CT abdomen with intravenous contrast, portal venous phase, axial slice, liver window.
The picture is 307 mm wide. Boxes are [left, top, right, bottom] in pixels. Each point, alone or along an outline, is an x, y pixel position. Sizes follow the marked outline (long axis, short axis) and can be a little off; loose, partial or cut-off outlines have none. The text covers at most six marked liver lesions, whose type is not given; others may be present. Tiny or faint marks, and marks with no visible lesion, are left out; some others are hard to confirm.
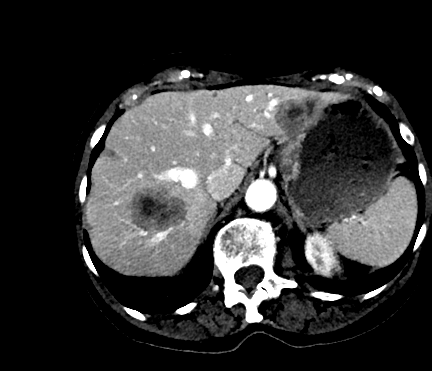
Findings: Two focal liver lesions are marked on this slice. (1) Hypoattenuating mass, 40 x 33 mm, in the right liver lobe, within [130, 185, 185, 230]. (2) 31 x 25 mm hypoattenuating lesion mainly in the left lobe, within [275, 98, 315, 134]. Lesion 1 measures about 75 HU against about 120 HU in the liver around it. It is partially enhancing, ranging from about 35 to 95 HU.
Impression: Multiple liver lesions in both lobes, up to 4.0 cm here.